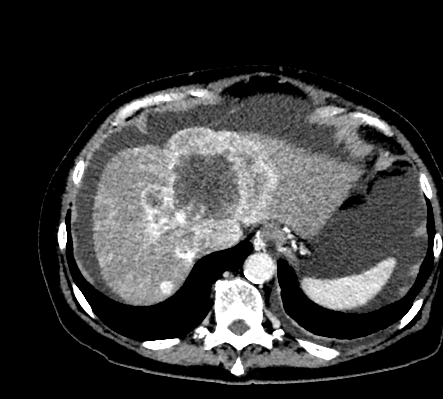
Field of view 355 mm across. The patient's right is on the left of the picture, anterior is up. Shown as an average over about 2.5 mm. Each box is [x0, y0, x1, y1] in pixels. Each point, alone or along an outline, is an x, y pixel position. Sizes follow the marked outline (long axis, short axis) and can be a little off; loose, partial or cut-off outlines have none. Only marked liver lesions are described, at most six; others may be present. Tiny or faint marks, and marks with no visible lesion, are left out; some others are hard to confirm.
CT of the liver, transverse slice, liver window, W 200 L 50.
Description: Two marked liver lesions are seen on this slice. (1) Large heterogeneous mass, in the liver, at (215, 179). (2) 1.0 x 0.9 cm hyperattenuating lesion in the right hepatic lobe, toward the back, outline 163,282 167,282 171,285 170,291 164,292 161,289 160,286. Lesion 1 is heterogeneous, ranging from about 15 to 110 HU. Its outline is notched, as when neighboring lesions touch.
Impression: Two liver lesions on this slice.